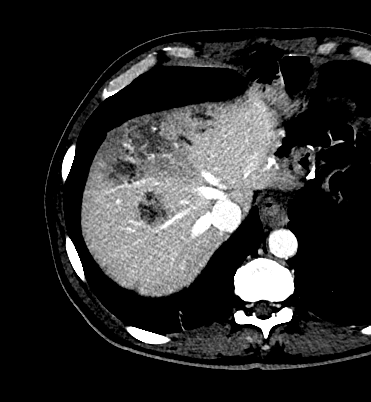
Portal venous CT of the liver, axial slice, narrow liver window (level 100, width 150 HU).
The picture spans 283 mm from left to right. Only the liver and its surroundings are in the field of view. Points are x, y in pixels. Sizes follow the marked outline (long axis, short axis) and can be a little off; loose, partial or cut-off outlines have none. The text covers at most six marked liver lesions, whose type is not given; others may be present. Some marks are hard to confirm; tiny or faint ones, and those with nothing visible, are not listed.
Three marked liver lesions are seen on this slice. (1) 6.3 x 4.2 cm oval hypoattenuating lesion mostly in the right hepatic lobe, at (145, 145). (2) Round hypoattenuating lesion, 2.4 x 2.0 cm, in the right liver lobe, at (151, 211). (3) Hypoattenuating lesion in the liver, at (200, 113). Lesion 1's attenuation is about 85 HU; the adjacent liver is about 110 HU. It enhances unevenly, from about 55 to 115 HU.